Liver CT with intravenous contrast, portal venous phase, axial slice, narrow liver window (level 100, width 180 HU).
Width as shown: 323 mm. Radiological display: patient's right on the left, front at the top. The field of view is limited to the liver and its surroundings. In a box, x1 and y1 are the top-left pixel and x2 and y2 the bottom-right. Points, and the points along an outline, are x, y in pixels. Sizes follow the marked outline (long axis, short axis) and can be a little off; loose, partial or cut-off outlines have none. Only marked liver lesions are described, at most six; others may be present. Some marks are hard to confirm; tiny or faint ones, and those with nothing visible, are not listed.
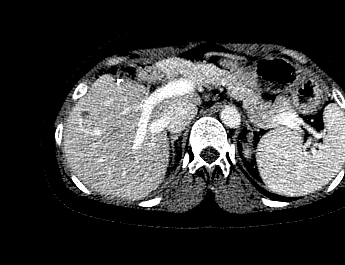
Description: Hypoattenuating lesion in the right liver lobe, about 0.8 cm. It is too small to characterize. It lies within x1=81 y1=111 x2=88 y2=117.
Summary: Hypoattenuating lesion in the right liver lobe, up to 8 mm here.